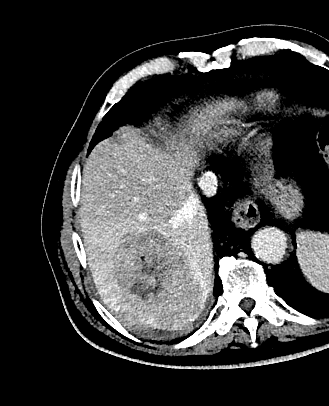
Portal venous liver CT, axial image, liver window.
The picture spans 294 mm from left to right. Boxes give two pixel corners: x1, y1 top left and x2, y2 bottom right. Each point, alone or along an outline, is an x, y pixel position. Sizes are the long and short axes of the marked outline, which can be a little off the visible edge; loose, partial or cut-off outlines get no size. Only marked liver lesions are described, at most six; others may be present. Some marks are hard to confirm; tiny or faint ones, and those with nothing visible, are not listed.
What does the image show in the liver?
This slice shows a slightly hypoattenuating mass in the right lobe, about 91 x 64 mm.
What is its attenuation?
It is hypoattenuating to the liver parenchyma by about 15 HU (75 versus 90 HU).
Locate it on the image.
It lies within x1=114 y1=230 x2=201 y2=318.